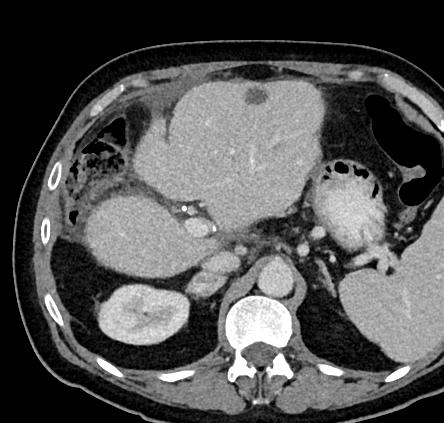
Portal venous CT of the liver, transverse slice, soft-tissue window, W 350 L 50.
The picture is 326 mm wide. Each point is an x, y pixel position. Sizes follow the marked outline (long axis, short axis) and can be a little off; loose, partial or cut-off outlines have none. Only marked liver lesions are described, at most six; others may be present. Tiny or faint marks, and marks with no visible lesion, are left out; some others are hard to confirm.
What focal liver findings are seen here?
This slice shows a hypoattenuating lesion in the left hepatic lobe, about 17 x 15 mm.
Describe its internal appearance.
It measures about 20 HU against about 105 HU in the liver around it. It is well defined.